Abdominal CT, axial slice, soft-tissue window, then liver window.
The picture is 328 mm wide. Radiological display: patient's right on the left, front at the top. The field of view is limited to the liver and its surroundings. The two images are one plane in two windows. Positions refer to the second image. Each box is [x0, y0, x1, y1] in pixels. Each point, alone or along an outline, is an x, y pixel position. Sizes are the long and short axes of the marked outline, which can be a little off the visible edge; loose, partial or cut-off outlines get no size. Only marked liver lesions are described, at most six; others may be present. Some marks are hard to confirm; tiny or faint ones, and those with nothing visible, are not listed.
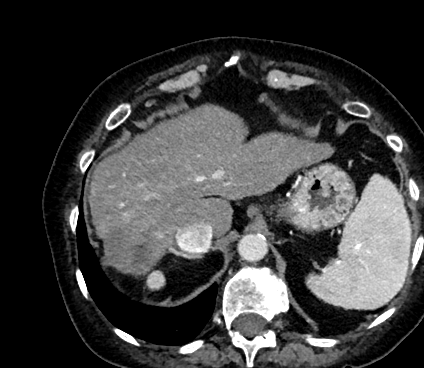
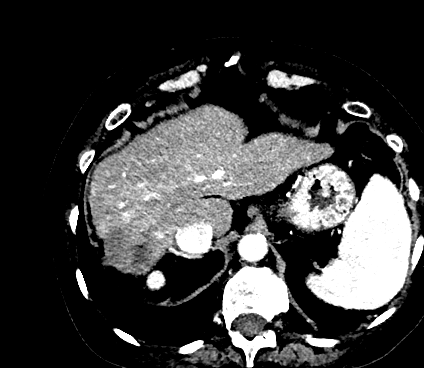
- Findings: Heterogeneous lesion in the liver.
- Position: (135, 253).
- Impression: Heterogeneous lesion in the liver on this slice.